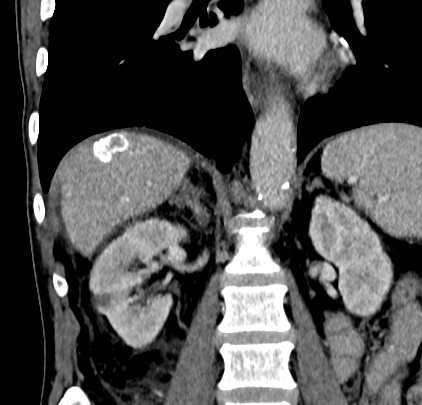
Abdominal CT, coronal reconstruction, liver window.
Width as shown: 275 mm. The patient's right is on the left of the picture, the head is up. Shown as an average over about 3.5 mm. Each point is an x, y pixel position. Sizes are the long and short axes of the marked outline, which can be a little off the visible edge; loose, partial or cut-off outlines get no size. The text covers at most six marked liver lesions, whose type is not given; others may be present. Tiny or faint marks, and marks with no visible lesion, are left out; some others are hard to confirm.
Description: This plane shows an ovoid hyperattenuating lesion in the right hepatic lobe, subcapsular, about 2.2 x 1.6 cm. It measures about 155 HU against about 80 HU in the liver around it.
Conclusion: Ovoid hyperattenuating lesion in the right hepatic lobe, 2.2 cm on this plane.